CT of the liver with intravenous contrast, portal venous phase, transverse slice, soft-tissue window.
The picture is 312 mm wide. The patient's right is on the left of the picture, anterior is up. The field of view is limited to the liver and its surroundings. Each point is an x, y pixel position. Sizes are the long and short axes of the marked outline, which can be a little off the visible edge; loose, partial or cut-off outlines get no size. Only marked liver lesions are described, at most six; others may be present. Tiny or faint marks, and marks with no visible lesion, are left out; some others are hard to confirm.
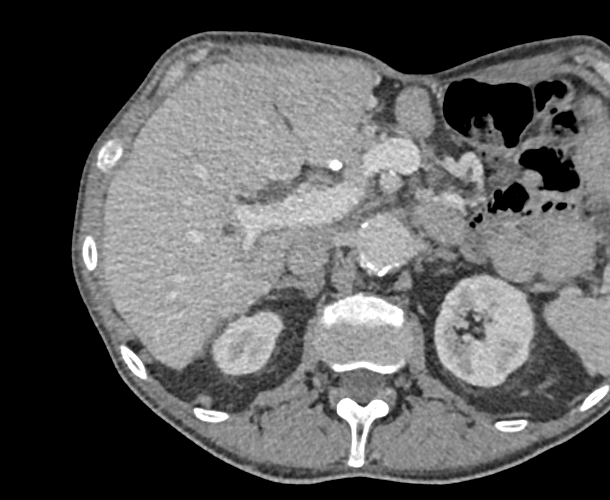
Hypoattenuating lesion in the right liver lobe, about 5 mm. At this size it is too small to characterize. It lies at (227, 231).